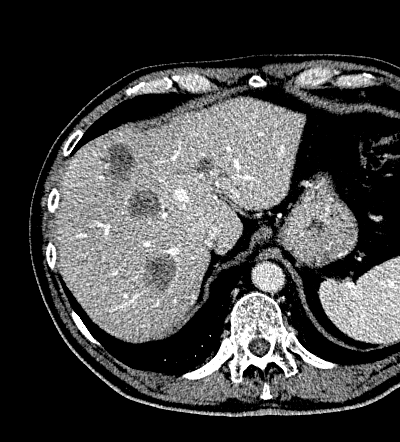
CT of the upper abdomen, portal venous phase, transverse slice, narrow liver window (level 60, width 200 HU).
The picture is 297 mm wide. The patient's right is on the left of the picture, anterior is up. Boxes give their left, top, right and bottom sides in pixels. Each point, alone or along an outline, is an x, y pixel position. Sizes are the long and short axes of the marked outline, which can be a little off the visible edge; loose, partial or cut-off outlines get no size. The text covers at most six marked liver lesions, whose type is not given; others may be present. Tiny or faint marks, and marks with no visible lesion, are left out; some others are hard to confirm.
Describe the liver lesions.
This slice shows four marked liver lesions. (1) Hypoattenuating, poorly enhancing lesion in the right liver lobe, toward the front, at (120, 160). (2) Round hypoattenuating, poorly enhancing focal lesion, 28 x 24 mm, in the right hepatic lobe, within left=144, top=254, right=176, bottom=290. (3) 25 x 23 mm rounded poorly enhancing, hypoattenuating focal lesion in the right hepatic lobe, within left=128, top=189, right=160, bottom=217. (4) 13 x 11 mm rounded hypoattenuating lesion in the liver, within left=196, top=158, right=212, bottom=172.
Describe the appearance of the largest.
Lesion 1 is hypoattenuating to the liver parenchyma by about 45 HU (40 versus 85 HU).